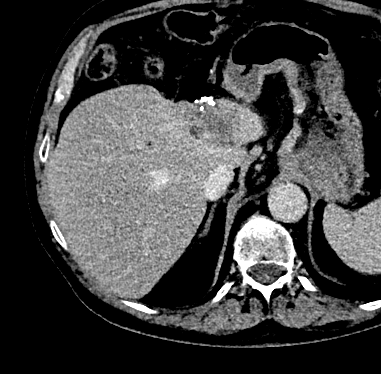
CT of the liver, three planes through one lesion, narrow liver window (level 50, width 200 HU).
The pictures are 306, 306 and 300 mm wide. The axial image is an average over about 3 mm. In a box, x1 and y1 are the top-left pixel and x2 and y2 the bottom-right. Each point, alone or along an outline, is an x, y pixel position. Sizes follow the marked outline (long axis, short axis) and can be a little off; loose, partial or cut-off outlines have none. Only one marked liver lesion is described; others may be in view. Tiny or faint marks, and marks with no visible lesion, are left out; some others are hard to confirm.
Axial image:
Round hypoattenuating lesion in the liver, about 3.7 x 3.2 cm. Its attenuation is about 50 HU; the adjacent liver is about 80 HU. It lies within x1=190 y1=107 x2=233 y2=144.
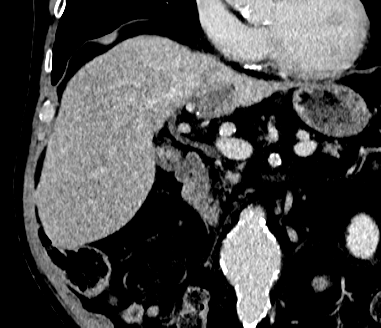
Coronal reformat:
Position: (215, 97).
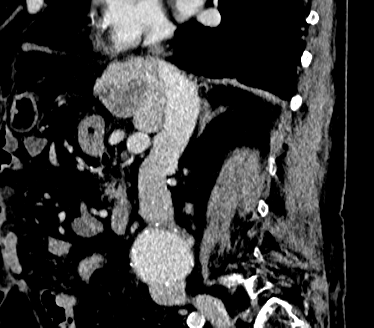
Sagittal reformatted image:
It lies at (126, 95).
Impression: Round hypoattenuating lesion in the liver.